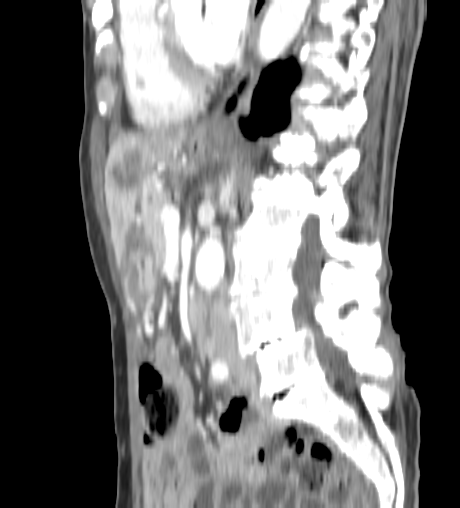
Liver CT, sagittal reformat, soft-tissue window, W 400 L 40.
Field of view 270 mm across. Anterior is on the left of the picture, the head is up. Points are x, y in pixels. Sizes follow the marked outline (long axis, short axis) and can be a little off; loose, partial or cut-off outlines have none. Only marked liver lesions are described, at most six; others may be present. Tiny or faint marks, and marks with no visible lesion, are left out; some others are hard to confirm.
{"findings": "Hypoattenuating focal lesion in the left lobe, about 27 x 22 mm.", "appearance": "It measures about 70 HU against about 135 HU in the liver around it. It is heterogeneous, ranging from about 45 to 110 HU. It is well circumscribed.", "impression": "Hypoattenuating focal lesion in the left lobe, 2.7 cm on this plane."}